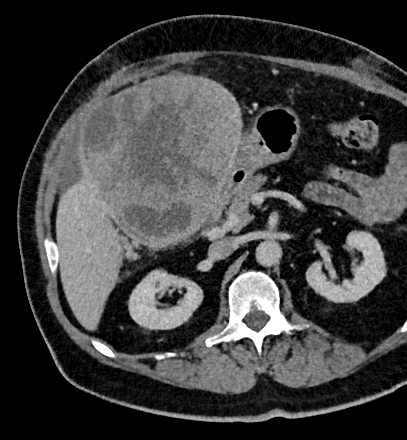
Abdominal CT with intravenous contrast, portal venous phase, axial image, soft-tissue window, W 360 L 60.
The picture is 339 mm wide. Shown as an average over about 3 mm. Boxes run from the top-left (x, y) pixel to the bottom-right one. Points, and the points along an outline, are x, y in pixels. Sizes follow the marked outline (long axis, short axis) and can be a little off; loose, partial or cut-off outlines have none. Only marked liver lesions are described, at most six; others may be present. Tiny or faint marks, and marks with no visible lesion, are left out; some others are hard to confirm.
A hypoattenuating mass lesion is seen in the liver; it measures about 145 by 120 mm on this slice. Its attenuation is about 50 HU; the adjacent liver is about 100 HU. It is partially enhancing, ranging from about 15 to 85 HU. Position: (81, 79) to (237, 245).